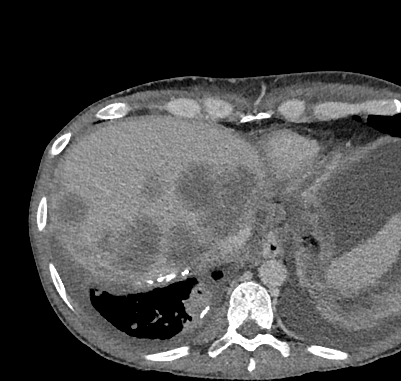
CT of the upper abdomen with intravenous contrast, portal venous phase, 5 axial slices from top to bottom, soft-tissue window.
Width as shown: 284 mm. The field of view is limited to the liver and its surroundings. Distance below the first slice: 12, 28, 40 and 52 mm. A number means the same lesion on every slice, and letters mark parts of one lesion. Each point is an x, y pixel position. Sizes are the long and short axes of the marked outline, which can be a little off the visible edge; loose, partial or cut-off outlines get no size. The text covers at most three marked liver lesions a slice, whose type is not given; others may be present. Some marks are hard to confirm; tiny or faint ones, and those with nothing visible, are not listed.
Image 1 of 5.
This slice shows three marked areas, which belong to two liver lesions. (1a) Large poorly enhancing, hypoattenuating part in the liver, at (223, 199). (2) Round hypoattenuating, poorly enhancing lesion, 25 x 24 mm, in the right hepatic lobe, at (71, 209). (1b) 18 x 14 mm hypoattenuating, poorly enhancing part in the right hepatic lobe, at (152, 188). Part 1a's attenuation is about 40 HU; the adjacent liver is about 80 HU. It could be a cluster of lesions or two adjacent lesions that have merged.
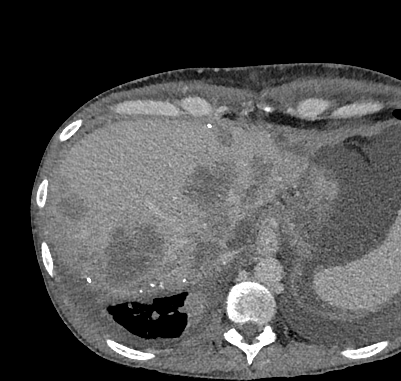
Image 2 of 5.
Three focal liver lesions are marked on this slice. (1) Large hypoattenuating, poorly enhancing mass, in the liver, at (134, 254). (2) 22 x 20 mm rounded hypoattenuating lesion in the right liver lobe, at (72, 207). (3) Rounded hypoattenuating, poorly enhancing lesion, 13 x 11 mm, in the left lobe, at (224, 137). Lesion 1 measures about 45 HU against about 80 HU in the liver around it. Its outline is notched, as when neighboring lesions touch.
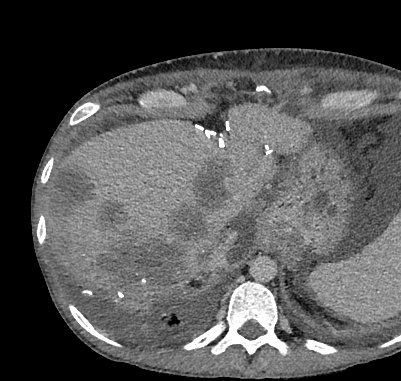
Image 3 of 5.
This slice shows three marked areas, which belong to two liver lesions. (1a) Hypoattenuating, poorly enhancing part, 122 x 77 mm overall, mainly in the right lobe, at (136, 256). (2) 42 x 33 mm hypoattenuating, poorly enhancing lesion in the right hepatic lobe, at (70, 188). (1b) 13 x 9 mm ovoid hypoattenuating part in the liver, at (205, 253). Part 1a's attenuation is about 40 HU; the adjacent liver is about 80 HU. It could be a cluster of lesions or two adjacent lesions that have merged.
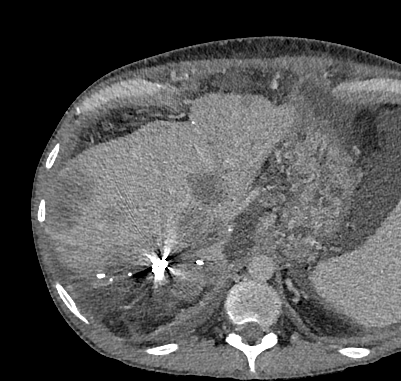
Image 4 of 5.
This slice shows five marked areas, which belong to three liver lesions. (1a) Hypoattenuating, poorly enhancing part, in the liver, at (208, 188). It is larger on the slices above. (2) Oval hypoattenuating, poorly enhancing lesion, 46 x 29 mm, in the right liver lobe, at (71, 190). (1b) Lobulated hypoattenuating part, in the right hepatic lobe, toward the back, at (129, 257). This slice passes near its lower end. Part 1a's attenuation is about 45 HU; the adjacent liver is about 85 HU. Its outline is notched, as when neighboring lesions touch.
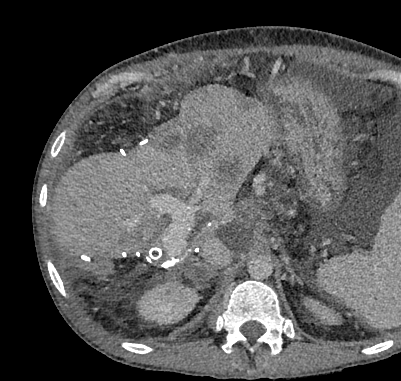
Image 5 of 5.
Three marked liver lesions are seen on this slice. (4) Poorly enhancing, hypoattenuating mass, 45 x 23 mm, in the liver, at (200, 141). (1) Hypoattenuating, poorly enhancing lesion, mainly in the left lobe, at (228, 171). It is larger on the slices above. (5) 10 x 8 mm hypoattenuating, poorly enhancing lesion in the left lobe, at (245, 104). Lesion 4's attenuation is about 45 HU; the adjacent liver is about 80 HU.
Summary: These slices show five marked liver lesions in both lobes.